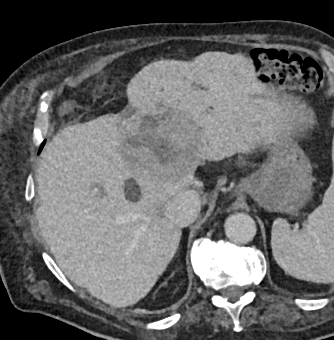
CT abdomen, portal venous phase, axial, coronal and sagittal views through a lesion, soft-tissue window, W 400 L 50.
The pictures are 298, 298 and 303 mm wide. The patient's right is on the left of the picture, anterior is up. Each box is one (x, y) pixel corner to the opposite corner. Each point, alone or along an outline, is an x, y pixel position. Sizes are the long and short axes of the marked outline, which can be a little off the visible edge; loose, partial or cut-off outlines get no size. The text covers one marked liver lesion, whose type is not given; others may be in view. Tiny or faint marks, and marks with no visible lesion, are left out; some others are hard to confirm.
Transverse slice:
There is a hypoattenuating lesion in the right hepatic lobe, measuring about 21 x 15 mm. Its attenuation is about 0 HU; the adjacent liver is about 100 HU. Its margin is well defined. Its bounding box is (124, 179) to (141, 201).
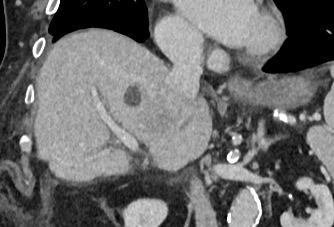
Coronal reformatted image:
19 x 15 mm. It lies within (124, 86) to (140, 105).
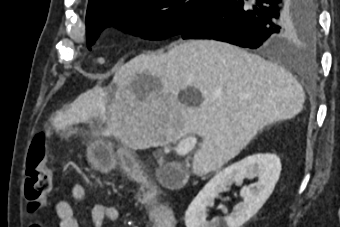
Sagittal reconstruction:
22 x 18 mm. Position: (179, 86) to (201, 107).
Summary: The lesion spans 16 mm transverse, 21 mm anteroposterior and 19 mm craniocaudal, volume about 3.1 mL.